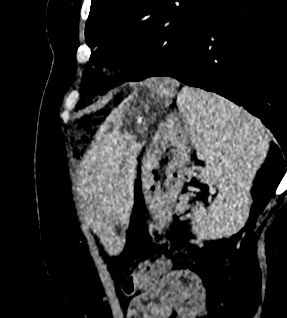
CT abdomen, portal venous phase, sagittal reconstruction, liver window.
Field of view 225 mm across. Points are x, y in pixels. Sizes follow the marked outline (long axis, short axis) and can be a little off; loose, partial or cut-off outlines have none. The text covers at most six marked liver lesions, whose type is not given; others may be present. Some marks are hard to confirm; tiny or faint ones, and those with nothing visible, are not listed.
This plane shows three marked areas, which belong to two liver lesions. (1a) 46 x 36 mm poorly enhancing, hypoattenuating part in the liver, at (144, 110). (2) Hypoattenuating focal lesion, 10 x 10 mm, in the liver, at (119, 229). (1b) 7 mm hypoattenuating part in the liver, at (109, 127). Part 1a is hypoattenuating to the liver parenchyma by about 30 HU (45 versus 75 HU).